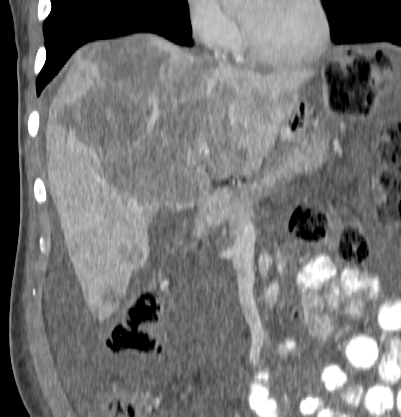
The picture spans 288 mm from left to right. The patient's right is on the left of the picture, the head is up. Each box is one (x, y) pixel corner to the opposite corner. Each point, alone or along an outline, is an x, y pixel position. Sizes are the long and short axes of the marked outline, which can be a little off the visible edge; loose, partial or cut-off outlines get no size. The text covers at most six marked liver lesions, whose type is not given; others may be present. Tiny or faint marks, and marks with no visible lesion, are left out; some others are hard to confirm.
Liver CT, portal venous phase, coronal reformatted image, abdominal window (level 50, width 400 HU).
At least three marked liver lesions are seen on this plane. (1) Large hypoattenuating lesion in the liver, at (161, 166). (2) 19 x 14 mm oval hypoattenuating lesion in the right lobe, within (119, 245) to (143, 263). (3) Poorly enhancing, hypoattenuating lesion in the right hepatic lobe, at (111, 295). This plane passes near its edge. Lesion 1 is hypoattenuating to the liver parenchyma by about 50 HU (55 versus 105 HU). It enhances only in part, measuring from about 25 to 90 HU. It could be a cluster of lesions or two adjacent lesions that have merged.